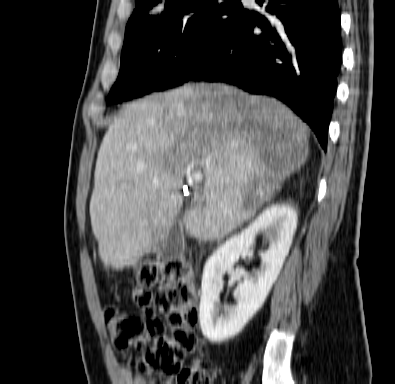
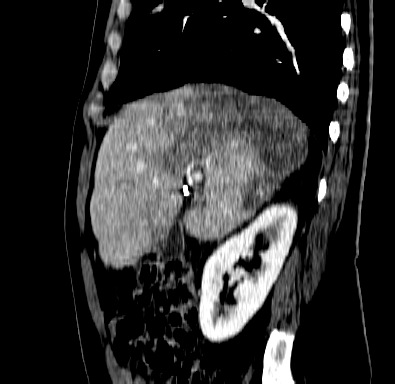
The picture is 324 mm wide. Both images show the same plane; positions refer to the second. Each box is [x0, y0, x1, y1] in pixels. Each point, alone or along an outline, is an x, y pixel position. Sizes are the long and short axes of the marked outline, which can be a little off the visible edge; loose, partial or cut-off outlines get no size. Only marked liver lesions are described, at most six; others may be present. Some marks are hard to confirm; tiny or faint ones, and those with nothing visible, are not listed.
Abdominal CT, sagittal reformat, shown in an abdominal window and a narrow liver window.
Description: Two focal liver lesions are marked on this plane. (1) Large hypoattenuating mass lesion, mainly in the right lobe, at (207, 128). (2) Hypoattenuating focal lesion, in the liver, at (158, 233). Lesion 1 is hypoattenuating to the liver parenchyma by about 45 HU (60 versus 105 HU). Its attenuation is heterogeneous, from about 30 to 90 HU. It could be a cluster of lesions or two adjacent lesions that have merged.
Summary: Multiple liver lesions.